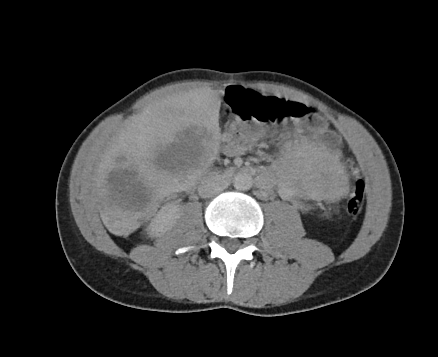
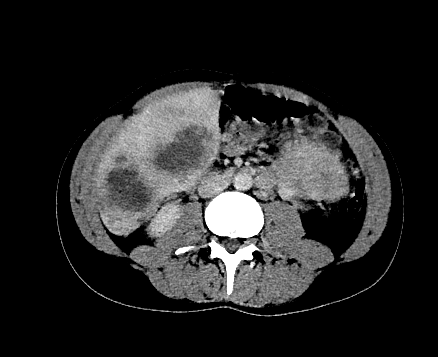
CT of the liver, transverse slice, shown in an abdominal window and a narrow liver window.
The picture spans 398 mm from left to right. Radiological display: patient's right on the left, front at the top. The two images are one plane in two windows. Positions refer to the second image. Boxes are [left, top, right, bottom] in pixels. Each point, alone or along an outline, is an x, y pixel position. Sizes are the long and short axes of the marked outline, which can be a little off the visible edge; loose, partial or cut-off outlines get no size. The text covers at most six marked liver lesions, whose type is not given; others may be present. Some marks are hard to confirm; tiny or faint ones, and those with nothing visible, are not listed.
Findings: Two focal liver lesions are marked on this slice. (1) 6.2 x 3.9 cm hypoattenuating lesion in the liver, within [149, 125, 213, 177]. (2) Hypoattenuating mass, 5.5 x 4.3 cm, in the right hepatic lobe, within [104, 155, 152, 211]. Lesion 1's attenuation is about 35 HU; the adjacent liver is about 80 HU.
IMPRESSION: Multiple liver lesions, up to 6.2 cm here.